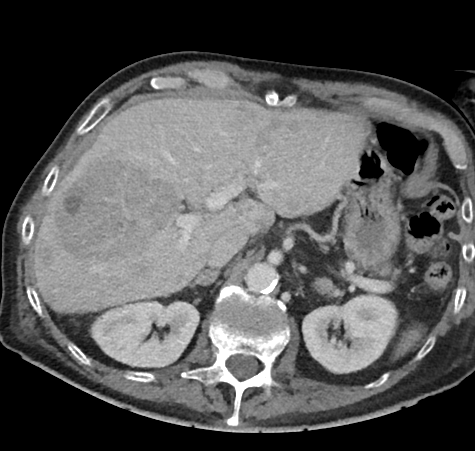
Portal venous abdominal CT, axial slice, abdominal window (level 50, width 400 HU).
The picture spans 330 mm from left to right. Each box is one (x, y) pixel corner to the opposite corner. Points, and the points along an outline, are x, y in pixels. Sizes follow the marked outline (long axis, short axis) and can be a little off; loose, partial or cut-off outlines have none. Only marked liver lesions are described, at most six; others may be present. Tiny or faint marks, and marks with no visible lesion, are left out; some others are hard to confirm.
This slice shows at least three marked areas that join into one lesion outside it. (1a) Hypoattenuating part, 91 by 72 mm, mostly in the right hepatic lobe, within (54, 157) to (180, 260). (1b) 14 by 11 mm hypoattenuating part in the right lobe, within (38, 246) to (53, 265). (1c) 11 by 8 mm ovoid hypoattenuating part in the right hepatic lobe, within (132, 263) to (146, 273). Part 1a measures about 85 HU against about 110 HU in the liver around it.